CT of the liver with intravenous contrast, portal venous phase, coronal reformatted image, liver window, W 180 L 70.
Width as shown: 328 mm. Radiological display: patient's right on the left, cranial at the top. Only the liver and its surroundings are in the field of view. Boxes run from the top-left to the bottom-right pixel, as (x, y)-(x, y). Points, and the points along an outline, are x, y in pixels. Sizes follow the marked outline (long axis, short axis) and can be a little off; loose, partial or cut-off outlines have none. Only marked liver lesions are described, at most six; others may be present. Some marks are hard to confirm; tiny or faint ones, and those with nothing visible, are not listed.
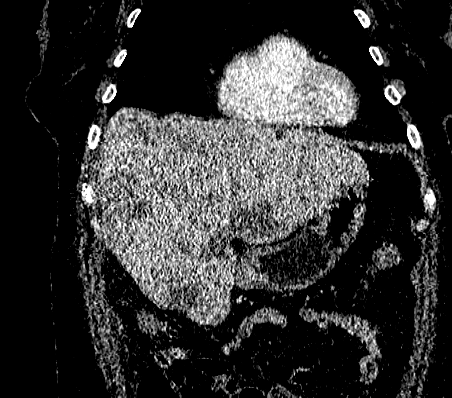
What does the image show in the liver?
This plane shows six marked areas, which belong to four liver lesions. (1a) Large hypoattenuating part, in the left hepatic lobe, at (247, 219). (2) Large mildly hypoattenuating lesion in the liver, subcapsular, at (177, 136). (1b) Hypoattenuating part mostly in the right hepatic lobe, at (124, 201). (3) Lobulated hypoattenuating mass lesion, in the liver, subcapsular, at (180, 296). (1c) 8 mm hypoattenuating part in the left lobe, outline (207, 195) (212, 195) (214, 198) (213, 203) (208, 204) (204, 200). (4) 8 by 6 mm hypoattenuating lesion in the left lobe, outline (279, 129) (282, 131) (283, 135) (282, 138) (277, 139) (276, 134). Lesion 4 is too small to characterize.
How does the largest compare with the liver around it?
Part 1a measures about 45 HU against about 85 HU in the liver around it. It enhances only in part, measuring from about 0 to 100 HU. It may consist of adjoining lesions.